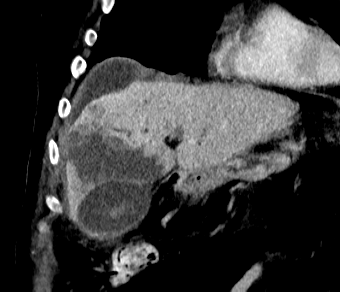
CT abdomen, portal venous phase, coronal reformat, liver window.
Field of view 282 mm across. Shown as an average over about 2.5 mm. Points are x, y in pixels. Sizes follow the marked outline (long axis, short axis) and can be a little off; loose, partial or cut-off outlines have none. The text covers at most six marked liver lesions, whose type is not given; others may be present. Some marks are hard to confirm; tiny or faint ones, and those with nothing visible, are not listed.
One marked liver lesion appears as two separate parts on this plane. (1a) Large hypoattenuating part, mostly in the right hepatic lobe, at (102, 160). (1b) Hypoattenuating part in the right lobe, at (96, 109). Part 1a measures about 30 HU against about 85 HU in the liver around it.